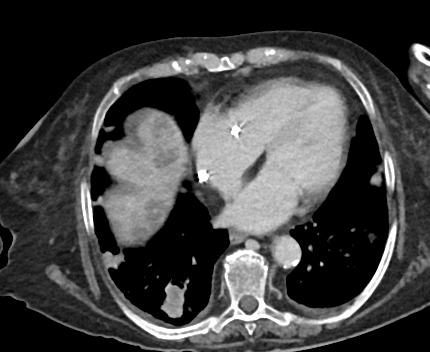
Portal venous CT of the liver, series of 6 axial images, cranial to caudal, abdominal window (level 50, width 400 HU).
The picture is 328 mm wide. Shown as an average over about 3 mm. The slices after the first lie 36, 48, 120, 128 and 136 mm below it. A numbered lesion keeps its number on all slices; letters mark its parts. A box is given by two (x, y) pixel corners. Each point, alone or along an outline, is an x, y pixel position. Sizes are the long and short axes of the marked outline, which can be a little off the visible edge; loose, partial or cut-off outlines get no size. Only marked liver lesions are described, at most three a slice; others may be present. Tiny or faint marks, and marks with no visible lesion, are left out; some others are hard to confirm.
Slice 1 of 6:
This slice shows two marked areas that join into one lesion outside it. (1a) Hypoattenuating part in the liver, at (163, 156). It is larger on the slices below. (1b) Hypoattenuating, poorly enhancing part in the right lobe, at (155, 210). This slice passes near its upper end. Part 1a's attenuation is about 65 HU; the adjacent liver is about 95 HU. It could be a cluster of lesions or two adjacent lesions that have merged.
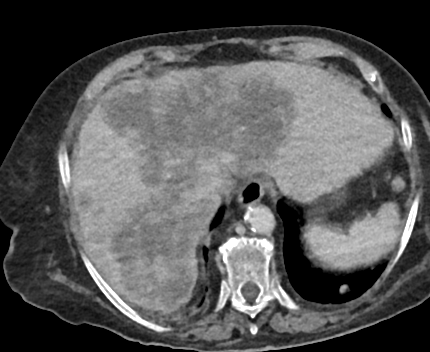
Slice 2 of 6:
This slice shows at least two marked areas that join into one lesion outside it. (1a) Hypoattenuating part in the liver, 198 by 109 mm overall, within (99, 69)-(297, 309). (1b) 15 by 12 mm hypoattenuating part in the right lobe, within (77, 193)-(92, 210). Part 1a measures about 55 HU against about 105 HU in the liver around it. It is partially enhancing, ranging from about 30 to 90 HU.
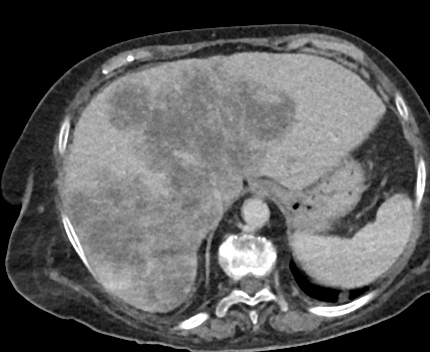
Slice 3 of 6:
(1) A hypoattenuating lesion is seen in the liver; it measures about 194 by 139 mm overall on this slice. It is hypoattenuating to the liver parenchyma by about 50 HU (60 versus 110 HU). It is partially enhancing, ranging from about 35 to 95 HU. It lies within (67, 61)-(296, 309).
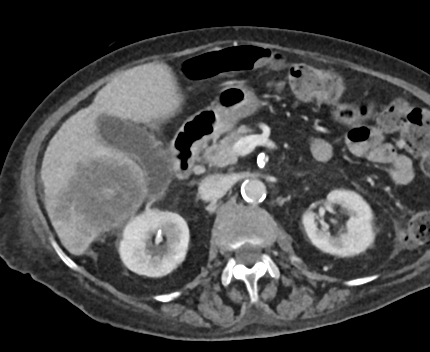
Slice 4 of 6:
(1) A large hypoattenuating mass is seen in the right lobe. It is larger on the slices above. It is hypoattenuating to the liver parenchyma by about 60 HU (50 versus 110 HU). It is partially enhancing, ranging from about 30 to 85 HU. Position: (101, 191).
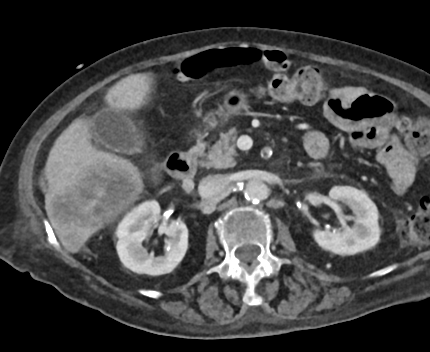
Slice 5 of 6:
One marked liver lesion appears as two separate parts on this slice. (1a) Large ovoid hypoattenuating part in the right liver lobe, at (102, 189). It is larger on the slices above. (1b) Hypoattenuating part, in the right hepatic lobe, posteriorly, at (74, 241). It is larger on the slices above. Part 1a measures about 55 HU against about 105 HU in the liver around it. It enhances only in part, measuring from about 30 to 85 HU.
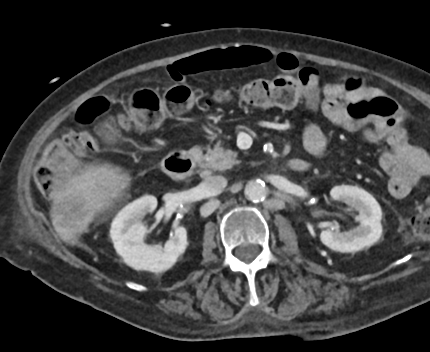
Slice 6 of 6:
One marked liver lesion appears as two separate parts on this slice. (1a) Hypoattenuating part in the right hepatic lobe, at (74, 211). It is larger on the slices above. (1b) Slightly hypoattenuating part in the right liver lobe, at (109, 193). This slice passes near its lower end. Part 1a measures about 70 HU against about 95 HU in the liver around it.
Conclusion: Marked liver lesions in both lobes; areas that are separate on one slice join above or below it.